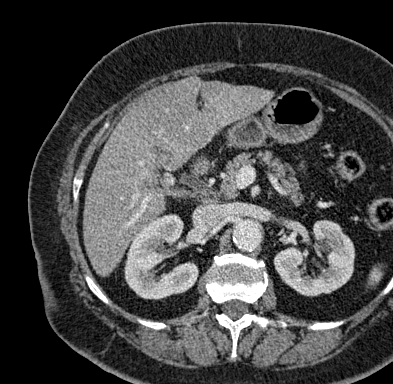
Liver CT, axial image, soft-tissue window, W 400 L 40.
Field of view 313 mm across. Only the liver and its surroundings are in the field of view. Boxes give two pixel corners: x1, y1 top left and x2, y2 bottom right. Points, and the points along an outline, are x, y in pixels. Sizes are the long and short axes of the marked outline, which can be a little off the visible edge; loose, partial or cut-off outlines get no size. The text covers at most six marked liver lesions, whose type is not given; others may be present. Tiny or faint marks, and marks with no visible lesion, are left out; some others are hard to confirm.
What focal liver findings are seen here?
Two focal liver lesions are marked on this slice. (1) Hypoattenuating focal lesion, in the liver, at (162, 156). (2) Hypoattenuating lesion, in the right liver lobe, at (149, 185).
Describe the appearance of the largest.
Lesion 1 measures about 60 HU against about 80 HU in the liver around it.